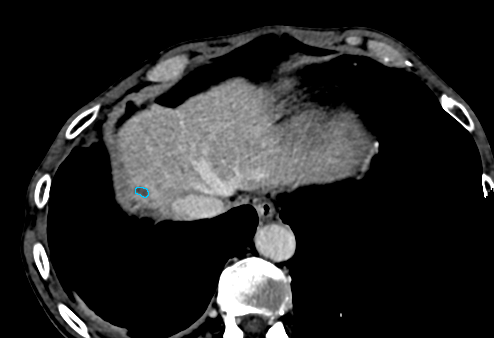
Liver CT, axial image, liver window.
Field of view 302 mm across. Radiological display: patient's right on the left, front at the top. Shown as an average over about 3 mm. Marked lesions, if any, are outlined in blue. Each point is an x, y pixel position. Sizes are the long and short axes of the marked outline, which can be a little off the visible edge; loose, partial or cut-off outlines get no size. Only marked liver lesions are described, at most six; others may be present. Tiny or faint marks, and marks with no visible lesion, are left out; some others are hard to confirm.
- Findings: Hypoattenuating focal lesion in the right liver lobe, about 0.8 x 0.4 cm.
- Impression: Hypoattenuating focal lesion in the right liver lobe, up to 8 mm here.